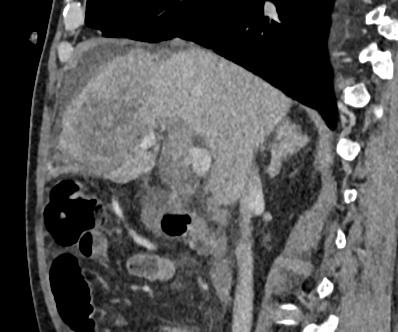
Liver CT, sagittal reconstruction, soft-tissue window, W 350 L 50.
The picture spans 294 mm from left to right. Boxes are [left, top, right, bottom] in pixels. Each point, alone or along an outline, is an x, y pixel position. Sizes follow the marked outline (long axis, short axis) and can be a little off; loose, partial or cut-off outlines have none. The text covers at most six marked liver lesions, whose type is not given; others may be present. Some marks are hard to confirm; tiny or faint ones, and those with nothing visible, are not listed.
- Findings: This plane shows two marked liver lesions. (1) Large hypoattenuating lesion, in the left lobe, at (107, 128). (2) Hypoattenuating lesion, in the left lobe, at (163, 56).
- Appearance: Lesion 1 measures about 60 HU against about 80 HU in the liver around it.
- Impression: Multiple liver lesions in the left lobe.